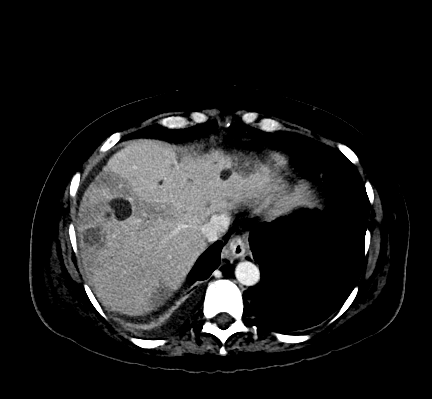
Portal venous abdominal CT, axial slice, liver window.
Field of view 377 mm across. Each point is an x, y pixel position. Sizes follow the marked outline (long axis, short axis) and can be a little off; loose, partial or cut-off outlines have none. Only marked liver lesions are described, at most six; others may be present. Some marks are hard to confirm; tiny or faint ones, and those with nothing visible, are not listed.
There are at least five marked areas on this slice; they are parts of at least two liver lesions. (1a) Lobulated hypoattenuating, poorly enhancing part, in the left hepatic lobe, at (243, 163). It is larger on the slices below. (1b) Hypoattenuating part, in the right liver lobe, at (119, 208). This slice passes near its upper end. (1c) Round hypoattenuating part in the right lobe, at (92, 236). It is larger on the slices below. (1d) Mildly hypoattenuating part in the right lobe, at (106, 179). This slice passes near its upper end. (2) Hypoattenuating focal lesion, 4 mm, in the liver, at (160, 182). At this size, lesion 2 is too small to characterize. Part 1a is hypoattenuating to the liver parenchyma by about 45 HU (40 versus 85 HU). It could be a cluster of lesions or two adjacent lesions that have merged.